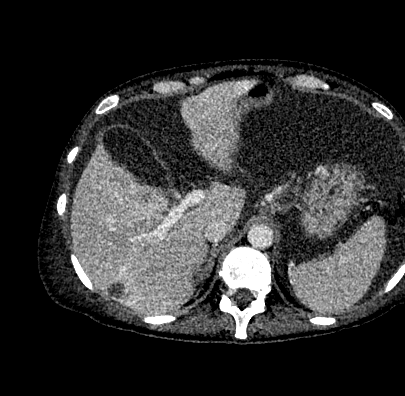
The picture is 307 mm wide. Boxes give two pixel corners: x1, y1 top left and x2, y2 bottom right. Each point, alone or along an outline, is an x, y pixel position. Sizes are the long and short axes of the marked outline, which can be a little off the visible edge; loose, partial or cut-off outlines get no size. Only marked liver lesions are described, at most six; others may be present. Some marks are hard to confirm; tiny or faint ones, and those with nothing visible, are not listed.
CT abdomen with intravenous contrast, portal venous phase, transverse slice, narrow liver window (level 90, width 200 HU).
Description: Two focal liver lesions are marked on this slice. (1) 13 by 12 mm round poorly enhancing, hypoattenuating lesion in the right hepatic lobe, toward the back, outline 117,282 121,283 124,288 123,294 119,297 113,296 108,292 109,286. (2) Hypoattenuating lesion, in the right hepatic lobe, at (147, 195). It is larger on the slices above. Lesion 1 is hypoattenuating to the liver parenchyma by about 65 HU (45 versus 110 HU). It is well defined.
Conclusion: Two liver lesions in the right lobe, the largest 1.3 cm on this slice.